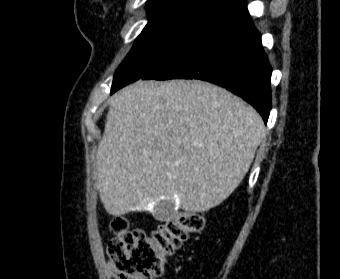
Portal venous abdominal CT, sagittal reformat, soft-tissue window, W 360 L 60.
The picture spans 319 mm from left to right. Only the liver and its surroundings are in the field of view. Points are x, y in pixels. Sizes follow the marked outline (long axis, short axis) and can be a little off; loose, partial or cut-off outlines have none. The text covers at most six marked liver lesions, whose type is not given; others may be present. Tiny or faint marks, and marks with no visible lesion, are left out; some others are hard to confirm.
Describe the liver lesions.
This plane shows a poorly enhancing, hypoattenuating focal lesion in the right liver lobe, abutting the liver capsule, about 26 x 23 mm.
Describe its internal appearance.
It is hypoattenuating to the liver parenchyma by about 35 HU (55 versus 90 HU).